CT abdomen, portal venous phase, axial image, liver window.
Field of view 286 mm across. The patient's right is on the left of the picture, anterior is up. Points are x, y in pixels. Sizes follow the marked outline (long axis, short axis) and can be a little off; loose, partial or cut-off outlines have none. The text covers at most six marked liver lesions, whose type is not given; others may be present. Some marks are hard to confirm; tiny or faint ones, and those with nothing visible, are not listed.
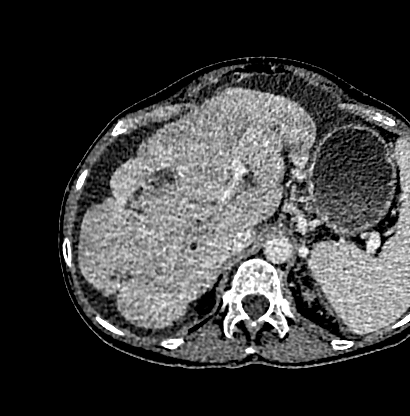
FINDINGS: This slice shows at least three marked liver lesions. (1) Hypoattenuating lesion, mostly in the right hepatic lobe, at (159, 181). (2) Faintly hypoattenuating lesion, in the left lobe, at (237, 132). (3) Hypoattenuating lesion, in the right hepatic lobe, toward the back, at (119, 276). Lesion 1 measures about 65 HU against about 105 HU in the liver around it. It is partially enhancing, ranging from about 25 to 105 HU.
IMPRESSION: Multiple liver lesions in both lobes. All are hypoattenuating to the liver.